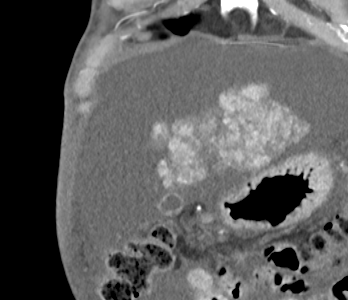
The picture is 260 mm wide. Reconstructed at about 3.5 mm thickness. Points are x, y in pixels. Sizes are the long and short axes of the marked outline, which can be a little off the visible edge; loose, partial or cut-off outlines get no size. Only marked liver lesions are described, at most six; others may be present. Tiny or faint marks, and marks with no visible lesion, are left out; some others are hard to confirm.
Abdominal CT, coronal reformat, soft-tissue window, W 400 L 40.
Large hyperattenuating lesion in the left hepatic lobe. It lies at (247, 133).